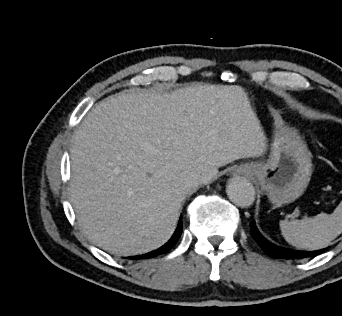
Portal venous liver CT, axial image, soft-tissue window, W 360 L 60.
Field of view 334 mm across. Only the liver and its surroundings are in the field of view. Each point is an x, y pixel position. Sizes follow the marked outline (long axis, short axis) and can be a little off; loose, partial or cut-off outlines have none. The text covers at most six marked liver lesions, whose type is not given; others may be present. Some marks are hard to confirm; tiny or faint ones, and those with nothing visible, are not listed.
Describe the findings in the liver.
This slice shows a hypoattenuating lesion in the right lobe, about 0.6 cm. It is too small to characterize.
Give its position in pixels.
It lies at (149, 174).